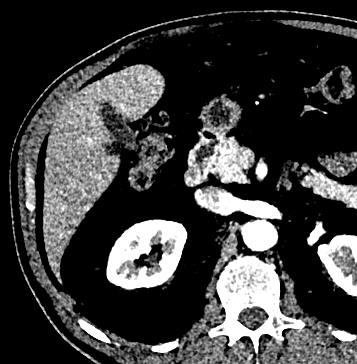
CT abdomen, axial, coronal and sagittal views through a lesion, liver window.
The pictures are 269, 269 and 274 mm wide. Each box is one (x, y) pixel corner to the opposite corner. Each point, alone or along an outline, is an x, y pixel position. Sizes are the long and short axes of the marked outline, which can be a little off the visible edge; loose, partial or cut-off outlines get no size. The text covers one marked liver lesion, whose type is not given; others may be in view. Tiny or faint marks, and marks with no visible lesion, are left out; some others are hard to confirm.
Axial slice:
A hypoattenuating lesion is seen in the right hepatic lobe, subcapsular; it measures about 1.2 x 1.0 cm on this slice. Its attenuation is about 0 HU; the adjacent liver is about 75 HU. Its margin is well defined. Position: (104, 143) to (118, 154).
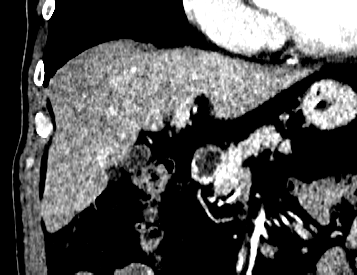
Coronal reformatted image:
1.1 x 1.0 cm. Location on the image: (105, 165) to (118, 178).
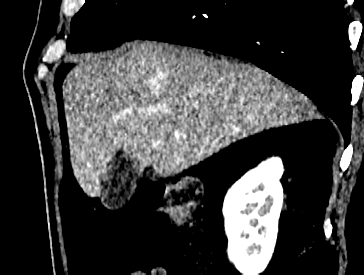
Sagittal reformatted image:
1.1 x 0.9 cm. Its bounding box is (143, 165) to (154, 178).
Impression: The lesion is 1.1 x 0.9 x 1.1 cm in extent (transverse x anteroposterior x craniocaudal), about 0.51 mL.